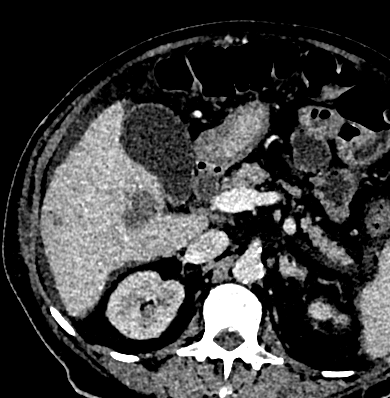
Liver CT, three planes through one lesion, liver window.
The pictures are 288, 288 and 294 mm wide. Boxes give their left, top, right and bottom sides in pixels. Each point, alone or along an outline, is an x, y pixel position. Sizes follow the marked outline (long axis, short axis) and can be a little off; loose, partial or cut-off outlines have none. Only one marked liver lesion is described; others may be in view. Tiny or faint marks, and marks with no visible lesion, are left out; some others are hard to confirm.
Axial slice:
Ovoid hypoattenuating mass mostly in the right hepatic lobe, about 3.1 x 2.2 cm. Its attenuation is about 40 HU; the adjacent liver is about 85 HU. Position: left=122, top=191, right=157, bottom=228.
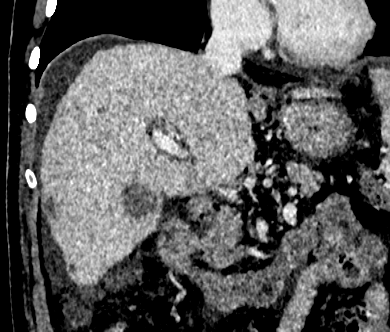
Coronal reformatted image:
3.1 x 2.6 cm. It lies within left=122, top=180, right=157, bottom=218.
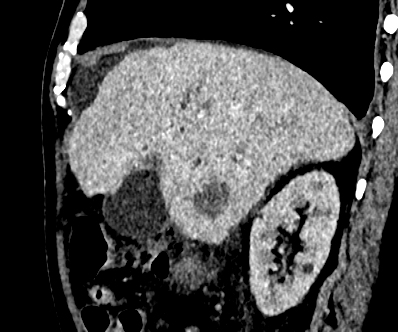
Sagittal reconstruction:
3.0 x 2.5 cm. Its bounding box is left=192, top=180, right=229, bottom=218.
Impression: The lesion spans 28 mm transverse, 30 mm anteroposterior and 29 mm craniocaudal, volume about 10 mL.